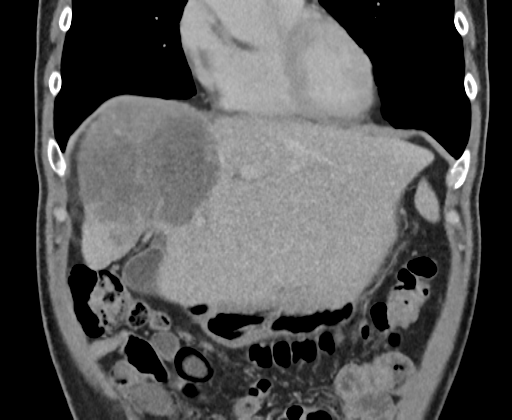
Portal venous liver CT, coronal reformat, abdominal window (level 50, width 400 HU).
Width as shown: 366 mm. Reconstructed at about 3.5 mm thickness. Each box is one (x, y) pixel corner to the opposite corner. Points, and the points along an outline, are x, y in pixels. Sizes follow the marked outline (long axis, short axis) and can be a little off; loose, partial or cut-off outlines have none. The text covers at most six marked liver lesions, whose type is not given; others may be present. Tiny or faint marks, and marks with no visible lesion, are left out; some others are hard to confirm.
Findings: Hypoattenuating mass lesion mostly in the right hepatic lobe, abutting the liver capsule, about 113 x 99 mm. It measures about 45 HU against about 95 HU in the liver around it. It is partially enhancing, ranging from about 20 to 75 HU. Its outline runs through 115,97 190,105 188,111 206,123 218,161 215,182 190,220 183,224 147,221 124,245 112,240 111,225 99,221 84,202 80,172 80,162 119,161 82,160 87,130 100,118 94,111 106,108 102,102.
Impression: Hypoattenuating mass lesion, 11.3 cm, mostly in the right hepatic lobe.